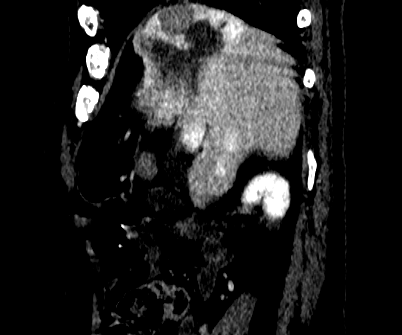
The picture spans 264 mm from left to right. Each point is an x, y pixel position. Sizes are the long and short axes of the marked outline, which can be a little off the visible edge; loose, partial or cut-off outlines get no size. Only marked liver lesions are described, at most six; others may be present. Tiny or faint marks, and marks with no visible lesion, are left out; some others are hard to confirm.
Abdominal CT with intravenous contrast, portal venous phase, sagittal reformatted image, liver window, W 200 L 120.
Description: A large lesion with heterogeneous contrast enhancement is seen mostly in the right hepatic lobe, subcapsular. It enhances only in part, measuring from about 35 to 170 HU. Its outline is notched, as when neighboring lesions touch. It lies at (188, 38).
Conclusion: Large lesion with heterogeneous contrast enhancement mostly in the right hepatic lobe on this plane.